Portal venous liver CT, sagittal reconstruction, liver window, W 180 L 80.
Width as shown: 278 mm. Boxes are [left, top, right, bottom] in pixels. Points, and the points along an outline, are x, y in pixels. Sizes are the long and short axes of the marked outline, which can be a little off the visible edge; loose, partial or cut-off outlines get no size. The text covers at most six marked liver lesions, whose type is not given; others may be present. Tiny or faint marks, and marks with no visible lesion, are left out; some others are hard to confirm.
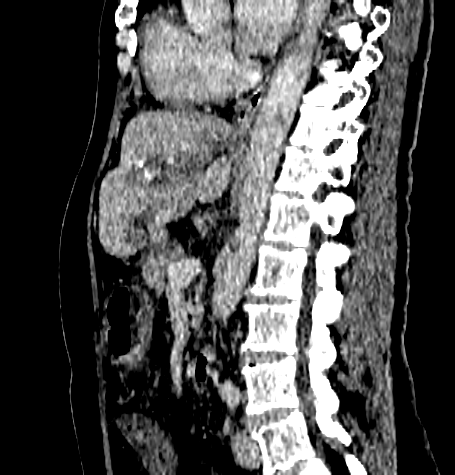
On this image: Two marked liver lesions are seen on this plane. (1) Hypoattenuating lesion in the liver, at (160, 166). (2) 27 x 12 mm hypoattenuating, poorly enhancing focal lesion in the left liver lobe, within [127, 207, 157, 242]. Lesion 1 measures about 60 HU against about 90 HU in the liver around it. It is partially enhancing, ranging from about 35 to 110 HU.
Impression: Two liver lesions on this plane.